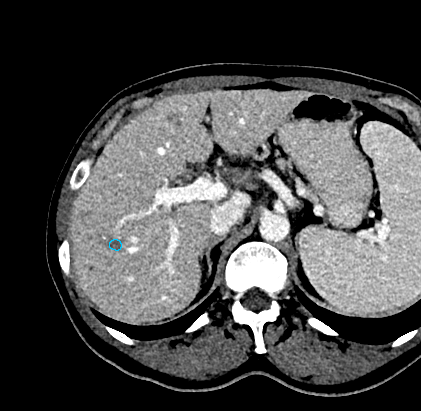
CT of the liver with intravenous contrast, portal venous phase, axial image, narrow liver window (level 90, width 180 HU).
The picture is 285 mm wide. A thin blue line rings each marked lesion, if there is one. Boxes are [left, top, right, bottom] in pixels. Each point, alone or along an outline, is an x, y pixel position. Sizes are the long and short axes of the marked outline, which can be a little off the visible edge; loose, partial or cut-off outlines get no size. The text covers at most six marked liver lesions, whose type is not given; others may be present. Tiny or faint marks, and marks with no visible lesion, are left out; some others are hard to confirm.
FINDINGS: This slice shows a hypoattenuating lesion in the right lobe, about 8 by 6 mm. It is too small to characterize.
Conclusion: Hypoattenuating lesion in the right lobe, up to 8 mm here.